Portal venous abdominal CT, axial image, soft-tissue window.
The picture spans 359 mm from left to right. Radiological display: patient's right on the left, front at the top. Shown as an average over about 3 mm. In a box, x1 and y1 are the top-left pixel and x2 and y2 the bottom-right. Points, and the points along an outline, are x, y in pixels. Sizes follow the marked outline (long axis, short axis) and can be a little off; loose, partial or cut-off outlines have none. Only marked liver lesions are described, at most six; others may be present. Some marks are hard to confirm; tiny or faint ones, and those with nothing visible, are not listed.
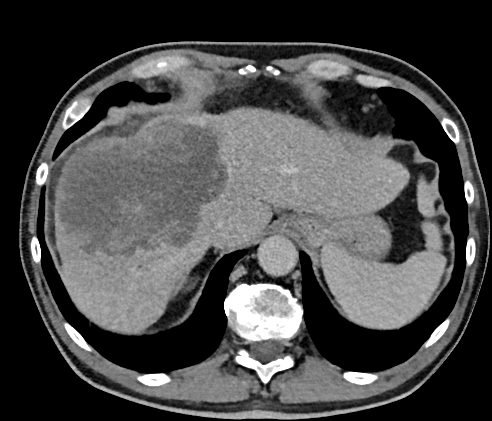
On this image: A hypoattenuating, poorly enhancing lesion is seen mainly in the right lobe; it measures about 132 x 91 mm on this slice. It is hypoattenuating to the liver parenchyma by about 50 HU (35 versus 85 HU). Position: x1=58 y1=120 x2=226 y2=255.
Summary: Hypoattenuating, poorly enhancing lesion, 13.2 cm, mainly in the right lobe.